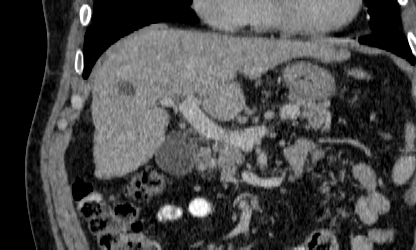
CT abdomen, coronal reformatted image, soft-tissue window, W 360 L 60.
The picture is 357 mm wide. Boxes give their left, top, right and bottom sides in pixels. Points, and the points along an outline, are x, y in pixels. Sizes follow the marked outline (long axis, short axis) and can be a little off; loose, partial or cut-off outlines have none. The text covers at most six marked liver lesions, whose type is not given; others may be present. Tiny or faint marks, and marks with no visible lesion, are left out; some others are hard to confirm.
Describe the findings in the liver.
There is a hypoattenuating lesion in the right liver lobe, measuring about 1.8 x 1.4 cm.
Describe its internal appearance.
It measures about 15 HU against about 75 HU in the liver around it.
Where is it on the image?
Location on the image: left=116, top=79, right=134, bottom=95.